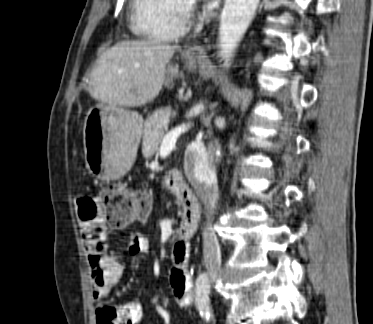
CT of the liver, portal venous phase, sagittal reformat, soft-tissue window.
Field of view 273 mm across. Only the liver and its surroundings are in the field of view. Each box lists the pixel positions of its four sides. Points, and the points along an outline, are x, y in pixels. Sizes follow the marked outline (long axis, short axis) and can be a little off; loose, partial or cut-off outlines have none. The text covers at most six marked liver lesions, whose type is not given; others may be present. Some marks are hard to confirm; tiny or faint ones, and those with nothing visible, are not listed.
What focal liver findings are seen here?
A hypoattenuating focal lesion is seen in the left hepatic lobe; it measures about 8 x 6 mm on this plane. It is too small to characterize.
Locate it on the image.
It lies within left=130, top=87, right=138, bottom=96.